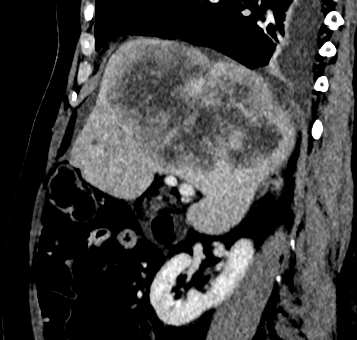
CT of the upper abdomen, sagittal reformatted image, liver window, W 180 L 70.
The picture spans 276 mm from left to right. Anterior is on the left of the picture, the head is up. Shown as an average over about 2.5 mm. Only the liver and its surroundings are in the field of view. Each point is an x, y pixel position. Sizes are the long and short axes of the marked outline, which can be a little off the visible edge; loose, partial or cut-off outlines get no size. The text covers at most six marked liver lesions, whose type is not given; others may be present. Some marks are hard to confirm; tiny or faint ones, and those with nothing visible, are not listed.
{"findings": "Two marked liver lesions are seen on this plane. (1) 139 x 86 mm hypoattenuating lesion in the liver, at (181, 123). (2) 4 mm hypoattenuating lesion in the left lobe, at (94, 142). Lesion 2 is too small to characterize.", "appearance": "Lesion 1 measures about 50 HU against about 85 HU in the liver around it. Its attenuation is heterogeneous, from about 20 to 80 HU.", "impression": "Multiple liver lesions, up to 13.9 cm here."}